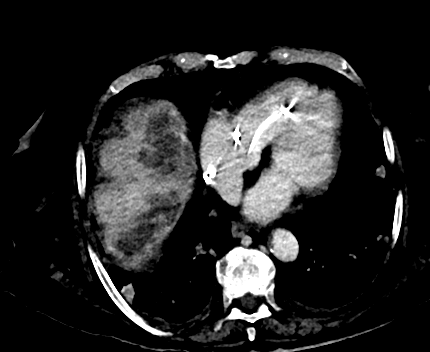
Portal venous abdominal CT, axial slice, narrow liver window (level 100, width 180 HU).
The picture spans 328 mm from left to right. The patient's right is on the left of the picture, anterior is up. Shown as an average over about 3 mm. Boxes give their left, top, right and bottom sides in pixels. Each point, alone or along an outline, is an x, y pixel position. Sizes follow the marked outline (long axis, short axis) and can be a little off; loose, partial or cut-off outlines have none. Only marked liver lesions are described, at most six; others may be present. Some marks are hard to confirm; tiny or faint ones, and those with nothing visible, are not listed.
Findings: One marked liver lesion appears as two separate parts on this slice. (1a) Large hypoattenuating part in the liver, at (164, 152). It is larger on the slices below. (1b) Large hypoattenuating part, in the right liver lobe, subcapsular, at (143, 238). This slice passes near its upper end. Part 1a is hypoattenuating to the liver parenchyma by about 40 HU (60 versus 100 HU).